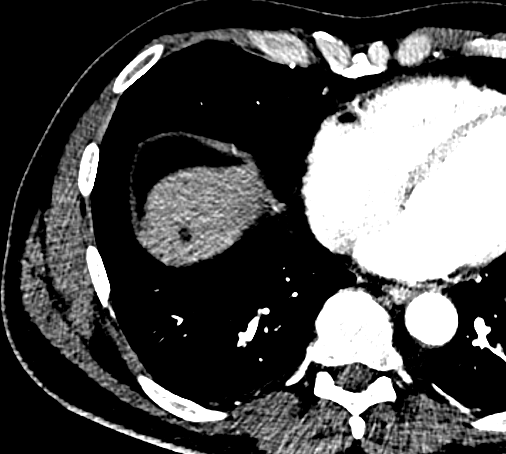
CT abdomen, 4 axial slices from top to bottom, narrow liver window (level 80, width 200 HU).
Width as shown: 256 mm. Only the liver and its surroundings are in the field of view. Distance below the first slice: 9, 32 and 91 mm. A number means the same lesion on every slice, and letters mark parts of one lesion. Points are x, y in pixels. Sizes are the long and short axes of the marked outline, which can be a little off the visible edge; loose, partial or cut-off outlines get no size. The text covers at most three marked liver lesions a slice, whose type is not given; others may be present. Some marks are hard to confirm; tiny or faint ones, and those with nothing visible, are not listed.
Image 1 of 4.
(1) Hypoattenuating lesion in the right lobe, about 8 x 6 mm. It is too small to characterize. It lies at (184, 234).
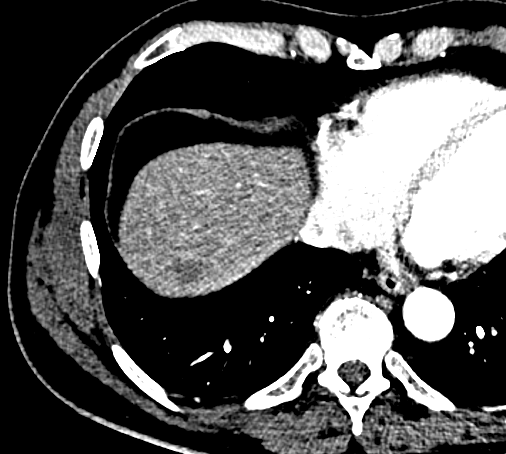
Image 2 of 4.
(2) There is a hypoattenuating lesion in the right lobe, measuring about 14 x 11 mm. Its attenuation is about 60 HU; the adjacent liver is about 95 HU. It lies at (186, 271).
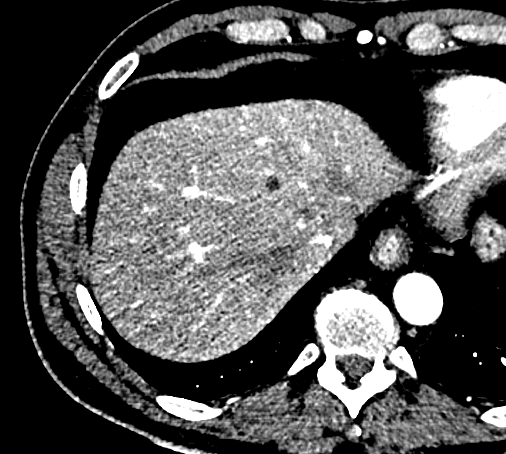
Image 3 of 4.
(3) A hypoattenuating focal lesion is seen in the liver; it measures about 7 mm on this slice. It is too small to characterize. Position: (272, 183).
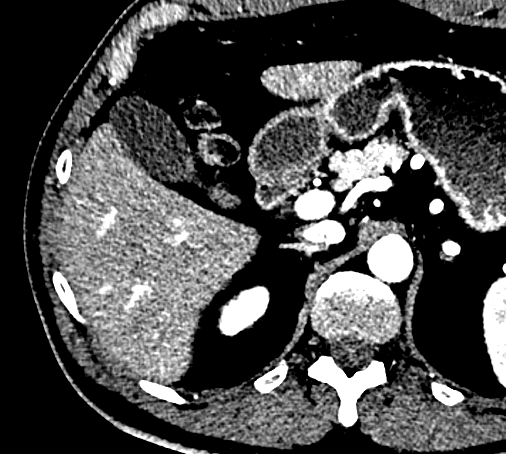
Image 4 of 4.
No marked lesion here. Liver attenuation is about 100 HU.
Summary: The scan holds three marked liver lesions. The largest spans 14 mm transverse, 12 mm anteroposterior and 11 mm craniocaudal, volume about 0.81 mL.